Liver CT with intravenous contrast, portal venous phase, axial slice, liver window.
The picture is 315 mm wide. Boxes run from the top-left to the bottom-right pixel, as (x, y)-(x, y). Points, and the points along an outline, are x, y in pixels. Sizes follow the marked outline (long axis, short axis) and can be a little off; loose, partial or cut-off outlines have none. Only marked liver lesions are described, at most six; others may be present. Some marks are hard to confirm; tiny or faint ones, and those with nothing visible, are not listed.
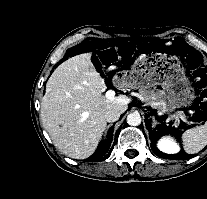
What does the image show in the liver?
There is a hypoattenuating lesion in the right liver lobe, measuring about 5 mm. At this size it is too small to characterize.
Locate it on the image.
It lies within (59, 124)-(61, 127).